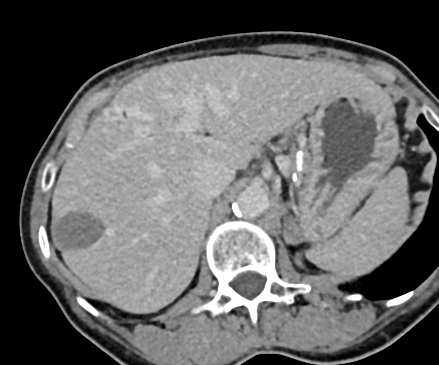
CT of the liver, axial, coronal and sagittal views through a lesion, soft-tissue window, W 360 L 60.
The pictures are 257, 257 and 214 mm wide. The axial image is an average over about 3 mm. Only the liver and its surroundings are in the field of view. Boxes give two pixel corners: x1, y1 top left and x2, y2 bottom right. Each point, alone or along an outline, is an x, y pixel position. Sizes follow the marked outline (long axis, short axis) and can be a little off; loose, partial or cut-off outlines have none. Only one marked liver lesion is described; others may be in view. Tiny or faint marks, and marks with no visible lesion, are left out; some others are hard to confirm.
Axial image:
Hypoattenuating lesion in the right hepatic lobe, about 2.9 x 2.2 cm. It measures about 50 HU against about 110 HU in the liver around it. Its margin is well defined. Outline: 72,212 88,213 97,218 103,226 99,237 87,246 66,248 56,239 56,224 61,218.
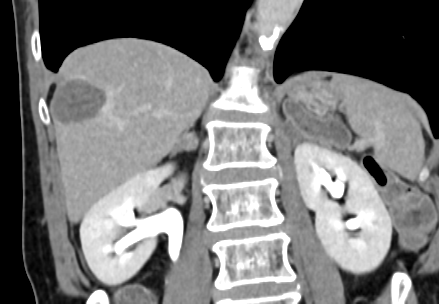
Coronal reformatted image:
3.0 x 2.5 cm. Outline: 70,80 81,80 101,90 103,101 93,117 85,118 80,122 70,122 66,124 65,122 61,122 56,115 55,101 62,85.
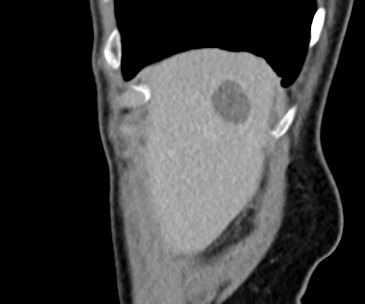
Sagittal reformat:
2.7 x 2.0 cm. Its outline runs through 224,80 232,80 238,84 249,102 249,112 245,120 239,124 226,122 218,115 214,108 212,96.
IMPRESSION: The lesion has a longest axial diameter of 29 mm over all slices, spans 26 mm from top to bottom and holds about 8.1 mL.